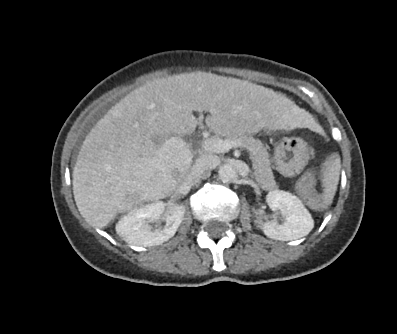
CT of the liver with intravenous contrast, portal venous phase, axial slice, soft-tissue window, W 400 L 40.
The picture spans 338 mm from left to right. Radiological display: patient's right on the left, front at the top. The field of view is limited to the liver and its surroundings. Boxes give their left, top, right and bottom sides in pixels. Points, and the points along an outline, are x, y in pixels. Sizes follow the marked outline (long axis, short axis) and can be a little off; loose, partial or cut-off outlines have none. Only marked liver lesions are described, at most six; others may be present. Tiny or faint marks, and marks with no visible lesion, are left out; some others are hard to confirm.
Two focal liver lesions are marked on this slice. (1) Hypoattenuating lesion in the right liver lobe, at (132, 199). It is larger on the slices above. (2) 10 by 8 mm hypoattenuating focal lesion in the liver, outline (174, 169) (177, 169) (180, 172) (180, 177) (177, 179) (175, 179) (171, 174) (172, 170). Lesion 1's attenuation is about 95 HU; the adjacent liver is about 115 HU.